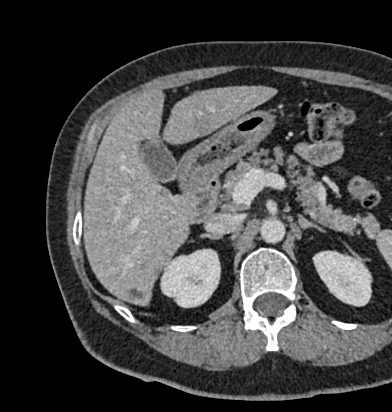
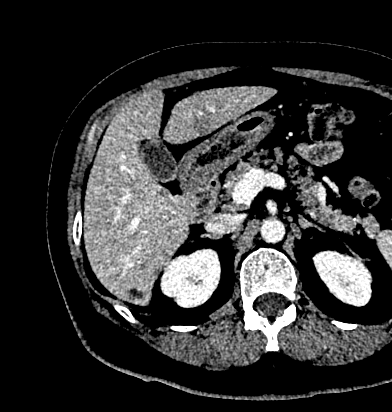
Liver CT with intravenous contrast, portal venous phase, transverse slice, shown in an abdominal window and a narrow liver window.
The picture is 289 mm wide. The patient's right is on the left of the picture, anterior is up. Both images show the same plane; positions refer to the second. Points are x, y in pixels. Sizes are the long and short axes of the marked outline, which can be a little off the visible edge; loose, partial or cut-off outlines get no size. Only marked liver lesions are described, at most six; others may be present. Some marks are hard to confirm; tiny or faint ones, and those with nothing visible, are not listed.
Two focal liver lesions are marked on this slice. (1) Hypoattenuating lesion, in the liver, at (201, 124). (2) 1.1 x 0.8 cm hypoattenuating focal lesion in the right hepatic lobe, posteriorly, at (134, 293). Lesion 1 is hypoattenuating to the liver parenchyma by about 25 HU (60 versus 85 HU).